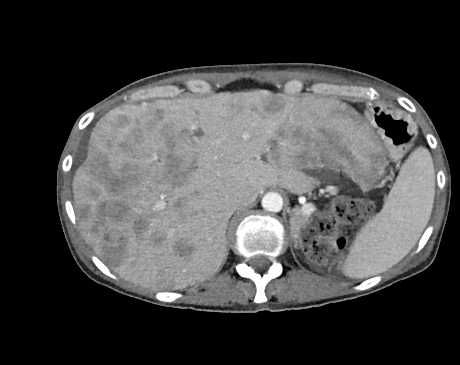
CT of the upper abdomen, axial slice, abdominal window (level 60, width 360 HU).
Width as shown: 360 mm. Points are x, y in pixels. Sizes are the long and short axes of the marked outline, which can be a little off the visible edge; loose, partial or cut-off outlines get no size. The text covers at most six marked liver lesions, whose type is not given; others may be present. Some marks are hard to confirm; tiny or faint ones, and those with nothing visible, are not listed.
{"findings": "This slice shows at least six marked areas, which belong to at least five liver lesions. (1a) Large lobulated hypoattenuating part mostly in the right hepatic lobe, at (130, 160). (2) Large hypoattenuating mass, mostly in the left hepatic lobe, at (317, 146). (3) Round hypoattenuating lesion, 18 by 16 mm, in the right liver lobe, toward the back, at (183, 247). (4) Rounded hypoattenuating lesion, 18 by 16 mm, in the left lobe, at (272, 104). (1b) Round hypoattenuating part, 14 by 12 mm, in the right lobe, toward the back, at (157, 238). (5) 13 by 12 mm round hypoattenuating focal lesion in the right hepatic lobe, at (178, 205).", "appearance": "Part 1a measures about 85 HU against about 105 HU in the liver around it. It is heterogeneous, ranging from about 55 to 110 HU. It could be a cluster of lesions or two adjacent lesions that have merged.", "impression": "Multiple liver lesions in both lobes. All are hypoattenuating to the liver."}